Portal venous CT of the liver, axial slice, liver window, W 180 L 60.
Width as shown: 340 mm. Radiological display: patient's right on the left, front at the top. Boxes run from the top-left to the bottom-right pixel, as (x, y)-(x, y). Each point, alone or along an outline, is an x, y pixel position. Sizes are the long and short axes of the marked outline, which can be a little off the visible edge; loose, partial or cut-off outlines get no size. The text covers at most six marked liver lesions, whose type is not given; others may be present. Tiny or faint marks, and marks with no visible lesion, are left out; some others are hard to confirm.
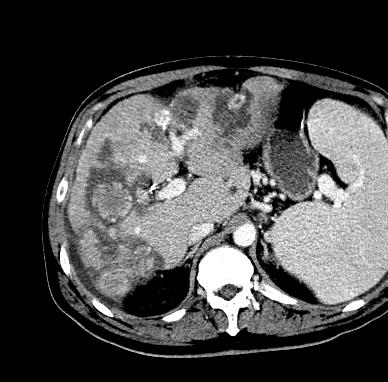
- Findings: There are at least five marked areas on this slice; they are parts of at least three liver lesions. (1a) Hypoattenuating part in the right lobe, 13.3 x 7.9 cm overall, within (74, 139)-(164, 290). (1b) 5.4 x 3.7 cm hypoattenuating part in the left lobe, outline (244, 89) (249, 91) (252, 95) (249, 106) (250, 122) (245, 128) (239, 132) (238, 135) (231, 142) (229, 147) (223, 146) (216, 141) (217, 129) (213, 124) (212, 120) (212, 101) (214, 97) (220, 92) (228, 91) (233, 94) (237, 94) (240, 93). (1c) 2.9 x 2.7 cm round hypoattenuating, poorly enhancing part mostly in the left hepatic lobe, outline (182, 93) (190, 94) (199, 103) (197, 112) (194, 118) (187, 125) (176, 122) (169, 110) (169, 107) (172, 101) (179, 94). (2) 2.1 x 0.9 cm poorly enhancing, hypoattenuating lesion in the liver, outline (142, 123) (148, 123) (158, 129) (160, 131) (161, 136) (157, 138) (149, 131) (146, 130) (142, 131) (140, 129) (140, 126). (3) 0.8 cm hypoattenuating lesion in the liver, outline (232, 186) (236, 188) (236, 191) (232, 194) (229, 191) (230, 187). Lesion 3 is too small to characterize.
- Appearance: Part 1a's attenuation is about 55 HU; the adjacent liver is about 85 HU. It could be a cluster of lesions or two adjacent lesions that have merged.
- Impression: Multiple liver lesions in both lobes, up to 13.3 cm here. All are hypoattenuating to the liver.